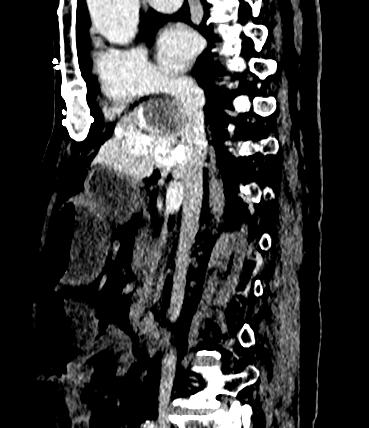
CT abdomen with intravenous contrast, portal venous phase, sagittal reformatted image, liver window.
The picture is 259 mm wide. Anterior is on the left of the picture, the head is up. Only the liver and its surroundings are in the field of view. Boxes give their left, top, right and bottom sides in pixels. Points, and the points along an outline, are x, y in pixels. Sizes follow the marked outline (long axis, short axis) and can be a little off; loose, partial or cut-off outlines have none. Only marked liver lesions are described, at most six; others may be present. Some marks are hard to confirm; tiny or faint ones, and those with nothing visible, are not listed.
On this image: This plane shows a lobulated heterogeneous mass in the liver. It may consist of adjoining lesions. It lies at (163, 116).
Conclusion: Lobulated heterogeneous mass in the liver.